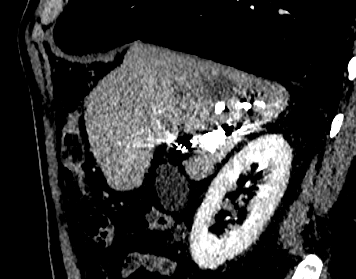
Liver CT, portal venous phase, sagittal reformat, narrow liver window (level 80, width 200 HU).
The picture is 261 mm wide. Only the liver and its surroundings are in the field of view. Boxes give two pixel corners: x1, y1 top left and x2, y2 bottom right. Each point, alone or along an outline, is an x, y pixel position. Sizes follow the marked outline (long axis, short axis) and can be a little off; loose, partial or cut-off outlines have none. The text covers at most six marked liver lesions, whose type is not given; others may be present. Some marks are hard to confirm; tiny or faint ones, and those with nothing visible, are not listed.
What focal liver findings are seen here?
One marked liver lesion appears as two separate parts on this plane. (1a) Hypoattenuating, poorly enhancing part, in the right lobe, at (211, 90). (1b) Hypoattenuating part in the right liver lobe, at (182, 95).
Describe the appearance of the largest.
Part 1a is hypoattenuating to the liver parenchyma by about 40 HU (35 versus 75 HU).